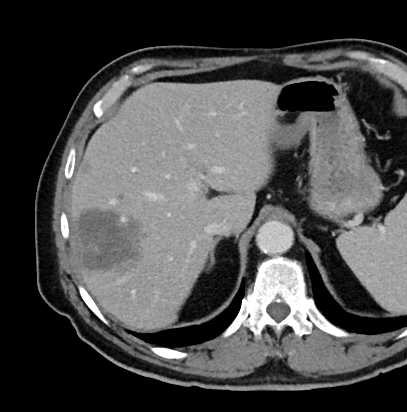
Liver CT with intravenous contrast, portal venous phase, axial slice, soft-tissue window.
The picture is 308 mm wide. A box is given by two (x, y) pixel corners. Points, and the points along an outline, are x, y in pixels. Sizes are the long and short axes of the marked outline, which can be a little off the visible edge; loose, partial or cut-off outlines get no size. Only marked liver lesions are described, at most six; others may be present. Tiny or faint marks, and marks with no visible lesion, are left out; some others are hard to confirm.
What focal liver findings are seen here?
This slice shows a hypoattenuating, poorly enhancing lesion in the right liver lobe, about 56 by 48 mm.
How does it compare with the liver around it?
It measures about 35 HU against about 85 HU in the liver around it.
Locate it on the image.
Its outline runs through (94, 208) (105, 211) (113, 211) (123, 222) (129, 220) (134, 220) (137, 222) (139, 226) (139, 234) (137, 241) (138, 257) (136, 260) (120, 267) (113, 267) (105, 270) (90, 270) (82, 265) (74, 249) (73, 222) (82, 212).